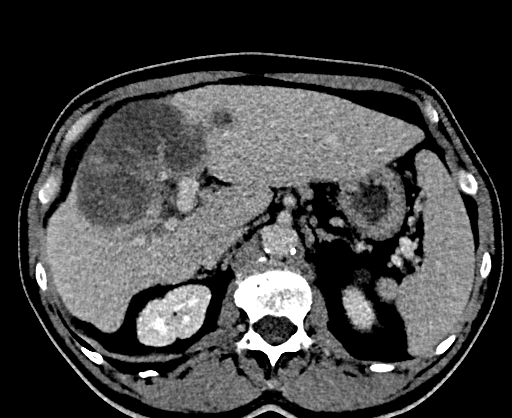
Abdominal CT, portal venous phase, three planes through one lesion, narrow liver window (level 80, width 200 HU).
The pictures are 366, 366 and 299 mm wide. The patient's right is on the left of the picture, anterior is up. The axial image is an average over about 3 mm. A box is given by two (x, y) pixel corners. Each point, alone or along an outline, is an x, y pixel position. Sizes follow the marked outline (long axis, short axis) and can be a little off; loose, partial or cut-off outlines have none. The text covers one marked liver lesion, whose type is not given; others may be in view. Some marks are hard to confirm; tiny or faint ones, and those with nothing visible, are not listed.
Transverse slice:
There is a poorly enhancing, hypoattenuating focal lesion in the left liver lobe, measuring about 1.6 x 1.5 cm. It measures about 50 HU against about 95 HU in the liver around it. It lies within (211, 110)-(232, 129).
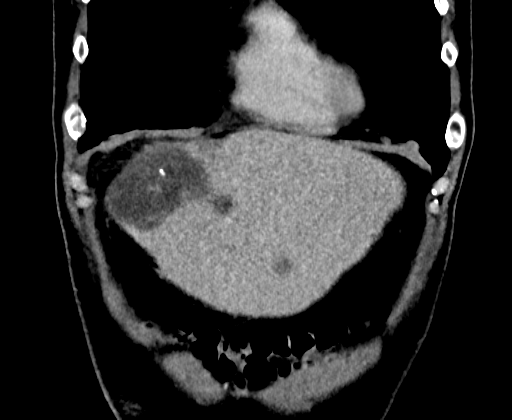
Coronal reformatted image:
1.7 x 1.6 cm. It lies within (211, 194)-(232, 214).
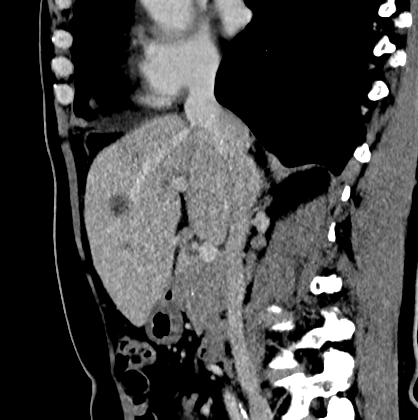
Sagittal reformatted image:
1.7 x 1.5 cm. Position: (109, 194)-(129, 216).
Summary: The lesion is 1.6 x 1.5 x 1.6 cm in extent (transverse x anteroposterior x craniocaudal), about 2 mL.